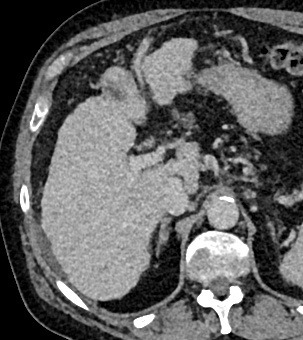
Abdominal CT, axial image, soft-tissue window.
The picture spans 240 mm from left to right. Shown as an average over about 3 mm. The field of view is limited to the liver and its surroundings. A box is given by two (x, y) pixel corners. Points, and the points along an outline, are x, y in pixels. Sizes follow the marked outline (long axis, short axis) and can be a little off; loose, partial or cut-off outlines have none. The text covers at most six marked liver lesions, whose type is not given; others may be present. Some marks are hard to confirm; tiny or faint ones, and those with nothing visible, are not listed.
FINDINGS: This slice shows a hypoattenuating focal lesion in the liver, subcapsular, about 26 x 22 mm. Its attenuation is about 65 HU; the adjacent liver is about 95 HU. It is heterogeneous, ranging from about 10 to 105 HU. Outline: (111, 70) (121, 70) (125, 74) (129, 85) (129, 92) (124, 99) (117, 100) (110, 98) (102, 90) (102, 79).
Impression: Hypoattenuating focal lesion in the liver, 2.6 cm on this slice.